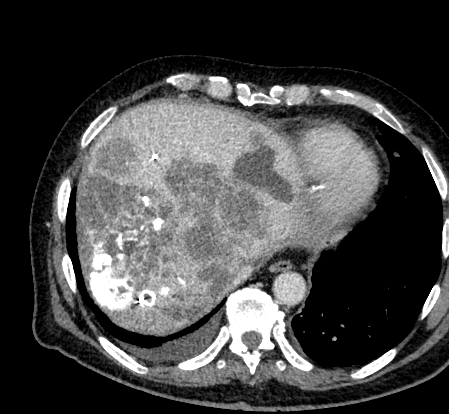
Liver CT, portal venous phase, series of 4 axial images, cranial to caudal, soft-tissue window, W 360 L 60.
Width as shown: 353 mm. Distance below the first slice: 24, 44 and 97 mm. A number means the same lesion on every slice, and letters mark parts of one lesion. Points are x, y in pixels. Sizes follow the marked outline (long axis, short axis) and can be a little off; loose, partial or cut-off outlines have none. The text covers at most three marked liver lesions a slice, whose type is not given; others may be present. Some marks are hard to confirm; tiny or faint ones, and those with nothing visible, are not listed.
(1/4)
(1) Lobulated heterogeneous mass in the liver, subcapsular, about 18.9 x 14.2 cm overall. It may consist of adjoining lesions. It contains markedly hyperattenuating material (over 500 HU).
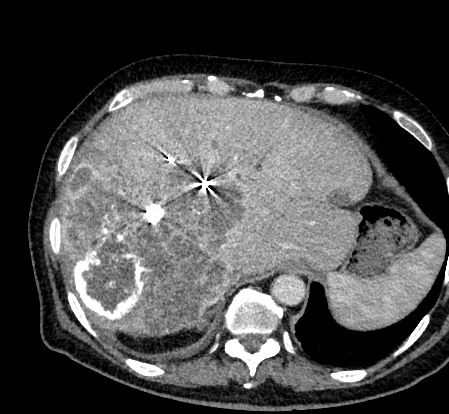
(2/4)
Two focal liver lesions are marked on this slice. (1) Lobulated heterogeneous mass lesion, 15.2 x 14.1 cm overall, mainly in the right lobe, at (134, 267). (2) 1.8 x 1.3 cm poorly enhancing, hypoattenuating focal lesion in the left hepatic lobe, at (337, 198). Lesion 1 may consist of adjoining lesions. It contains markedly hyperattenuating material (over 500 HU).
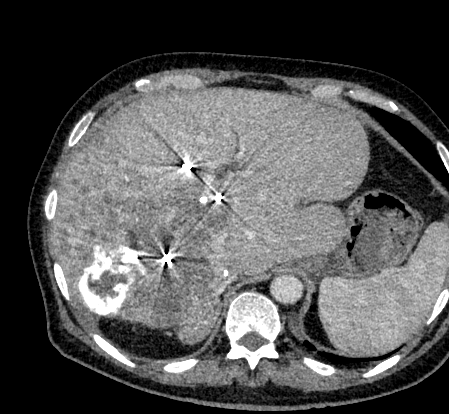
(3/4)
(1) There is a large lobulated heterogeneous mass lesion mainly in the right lobe. Its outline is notched, as when neighboring lesions touch. A markedly hyperattenuating focus of over 500 HU lies within it. Location on the image: (123, 266).
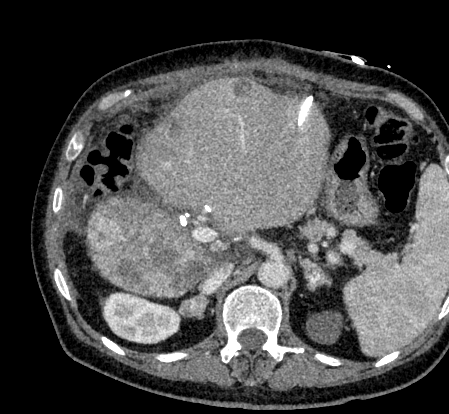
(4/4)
This slice shows three marked liver lesions. (1) Large oval hypoattenuating lesion mostly in the right hepatic lobe, abutting the liver capsule, at (137, 247). This slice passes near its lower end. (3) Poorly enhancing, hypoattenuating lesion, 1.6 x 1.4 cm, in the left liver lobe, at (241, 87). (4) Poorly enhancing, hypoattenuating lesion in the liver, at (173, 126). Lesion 1's attenuation is about 80 HU; the adjacent liver is about 100 HU. It shows heterogeneous contrast enhancement, from about 45 to 125 HU.
IMPRESSION: Four marked liver lesions are seen on these slices in both lobes.